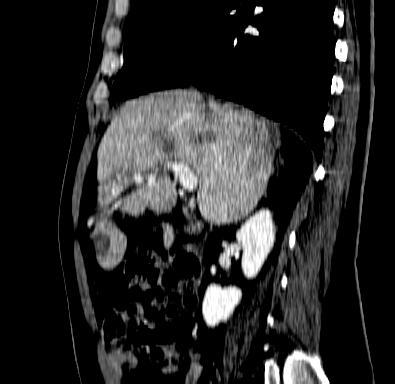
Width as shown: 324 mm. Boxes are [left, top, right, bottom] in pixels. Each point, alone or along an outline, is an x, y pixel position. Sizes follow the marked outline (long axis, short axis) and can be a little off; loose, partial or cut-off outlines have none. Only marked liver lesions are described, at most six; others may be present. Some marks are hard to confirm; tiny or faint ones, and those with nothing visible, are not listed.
Liver CT, sagittal reconstruction, narrow liver window (level 90, width 200 HU).
There are at least five marked areas on this plane; they are parts of at least two liver lesions. (1a) Hypoattenuating part, in the liver, at (161, 137). Only its margin lies in this plane. (2) 20 by 12 mm oval hypoattenuating lesion in the liver, subcapsular, within [95, 232, 109, 255]. (1b) Hypoattenuating part, in the liver, at (208, 137). Only its margin lies in this plane. (1c) Hypoattenuating part, in the right hepatic lobe, posteriorly, subcapsular, at (273, 130). Only its margin lies in this plane. (1d) Hypoattenuating part in the liver, at (207, 113). Only its margin lies in this plane. Part 1a measures about 70 HU against about 105 HU in the liver around it.